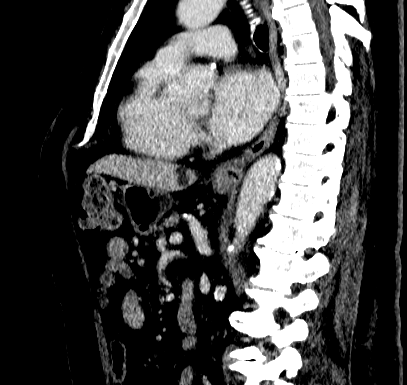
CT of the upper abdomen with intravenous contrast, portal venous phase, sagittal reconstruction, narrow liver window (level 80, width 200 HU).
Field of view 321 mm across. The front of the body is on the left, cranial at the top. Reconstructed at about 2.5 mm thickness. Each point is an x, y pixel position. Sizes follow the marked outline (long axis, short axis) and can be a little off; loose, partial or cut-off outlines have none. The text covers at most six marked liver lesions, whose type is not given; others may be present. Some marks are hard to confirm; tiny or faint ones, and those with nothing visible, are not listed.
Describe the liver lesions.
Ovoid hypoattenuating focal lesion in the left hepatic lobe, abutting the liver capsule, about 16 by 11 mm.
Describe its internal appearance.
It measures about 15 HU against about 95 HU in the liver around it.